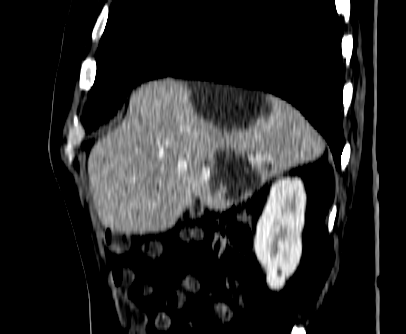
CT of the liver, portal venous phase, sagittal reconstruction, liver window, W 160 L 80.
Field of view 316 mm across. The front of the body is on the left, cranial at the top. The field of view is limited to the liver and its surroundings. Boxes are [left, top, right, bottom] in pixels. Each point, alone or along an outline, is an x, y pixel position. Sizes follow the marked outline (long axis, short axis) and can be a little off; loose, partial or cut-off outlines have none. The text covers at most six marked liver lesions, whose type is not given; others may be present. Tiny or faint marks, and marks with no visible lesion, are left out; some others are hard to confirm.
This plane shows at least two marked areas that join into one lesion outside it. (1a) 66 by 39 mm hypoattenuating part in the right liver lobe, within [189, 80, 270, 131]. (1b) Hypoattenuating part, 44 by 40 mm, in the right lobe, within [210, 148, 260, 202]. Part 1a's attenuation is about 25 HU; the adjacent liver is about 90 HU.